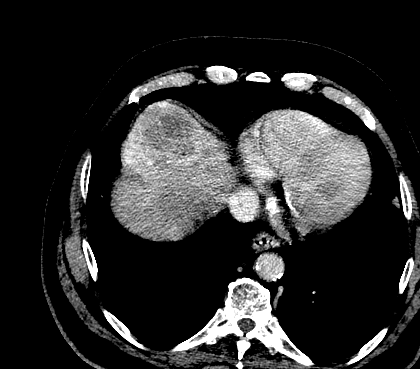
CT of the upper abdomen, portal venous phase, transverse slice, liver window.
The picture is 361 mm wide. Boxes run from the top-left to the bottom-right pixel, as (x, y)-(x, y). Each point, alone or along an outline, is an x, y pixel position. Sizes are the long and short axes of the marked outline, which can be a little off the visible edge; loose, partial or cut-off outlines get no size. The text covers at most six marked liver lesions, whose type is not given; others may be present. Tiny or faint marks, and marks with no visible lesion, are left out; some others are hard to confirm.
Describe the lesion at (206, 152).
Hypoattenuating lesion in the left hepatic lobe, about 0.7 cm.
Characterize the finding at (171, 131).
Hypoattenuating lesion in the liver, about 4.6 x 3.8 cm. It is hypoattenuating to the liver parenchyma by about 25 HU (70 versus 95 HU).